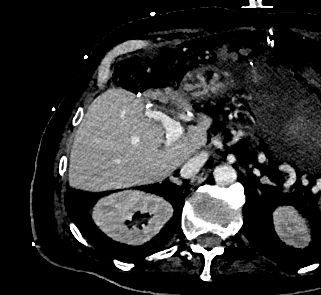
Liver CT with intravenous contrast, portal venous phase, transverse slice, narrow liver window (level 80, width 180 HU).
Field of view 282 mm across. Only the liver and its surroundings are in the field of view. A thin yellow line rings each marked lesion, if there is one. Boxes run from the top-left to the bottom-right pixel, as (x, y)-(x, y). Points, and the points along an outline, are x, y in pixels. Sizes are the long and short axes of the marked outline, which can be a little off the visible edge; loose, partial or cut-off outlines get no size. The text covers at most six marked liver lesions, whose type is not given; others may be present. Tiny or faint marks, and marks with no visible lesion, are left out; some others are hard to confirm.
On this image: No marked lesion here.